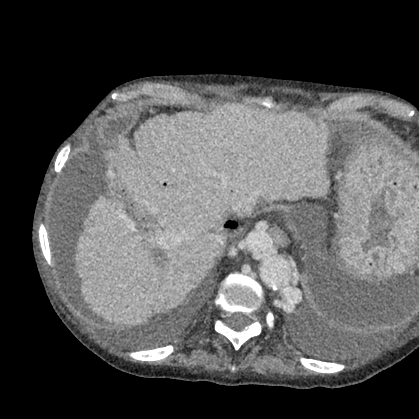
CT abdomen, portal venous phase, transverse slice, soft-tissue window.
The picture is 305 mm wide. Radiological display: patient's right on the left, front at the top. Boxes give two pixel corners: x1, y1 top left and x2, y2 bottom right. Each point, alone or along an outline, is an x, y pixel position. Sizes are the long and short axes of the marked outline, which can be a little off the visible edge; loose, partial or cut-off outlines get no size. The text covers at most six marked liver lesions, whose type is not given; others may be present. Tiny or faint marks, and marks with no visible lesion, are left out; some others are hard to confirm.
{"findings": "An ovoid poorly enhancing, hypoattenuating lesion is seen in the right hepatic lobe. This slice passes near its lower end.", "appearance": "It measures about 50 HU against about 100 HU in the liver around it.", "position": "(159, 256).", "impression": "Ovoid poorly enhancing, hypoattenuating lesion in the right hepatic lobe on this slice."}